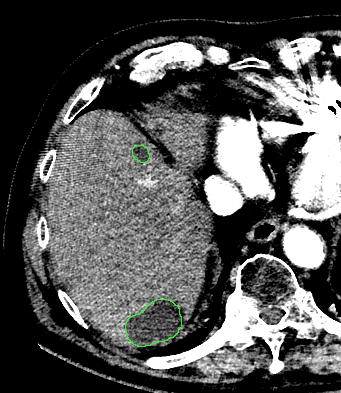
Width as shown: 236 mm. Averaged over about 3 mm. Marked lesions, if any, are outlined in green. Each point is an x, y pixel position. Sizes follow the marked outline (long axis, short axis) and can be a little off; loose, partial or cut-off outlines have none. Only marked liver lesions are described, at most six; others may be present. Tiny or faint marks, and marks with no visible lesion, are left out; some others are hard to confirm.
CT abdomen, transverse slice, narrow liver window (level 40, width 150 HU).
FINDINGS: Two marked liver lesions are seen on this slice. (1) 40 x 27 mm oval hypoattenuating lesion in the right hepatic lobe, posteriorly, at (160, 320). (2) Hypoattenuating lesion, 12 x 10 mm, in the right liver lobe, at (141, 153). Lesion 1 measures about 10 HU against about 45 HU in the liver around it.
IMPRESSION: Multiple liver lesions in the right lobe, up to 4.0 cm here.